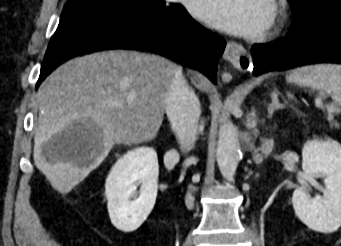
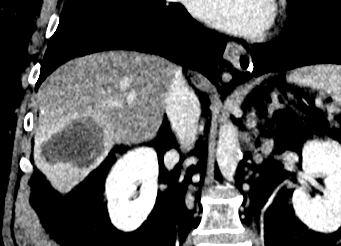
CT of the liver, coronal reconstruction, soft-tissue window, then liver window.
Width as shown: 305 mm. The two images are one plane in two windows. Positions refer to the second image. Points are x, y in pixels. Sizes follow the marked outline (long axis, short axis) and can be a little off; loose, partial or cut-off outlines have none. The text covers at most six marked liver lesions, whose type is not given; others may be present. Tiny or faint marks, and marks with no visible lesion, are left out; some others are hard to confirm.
Findings: This plane shows a hypoattenuating mass in the right hepatic lobe, about 5.8 x 4.3 cm. Its attenuation is about 25 HU; the adjacent liver is about 80 HU. It is well circumscribed.
IMPRESSION: Hypoattenuating mass in the right hepatic lobe, up to 5.8 cm here.